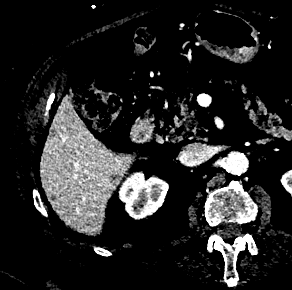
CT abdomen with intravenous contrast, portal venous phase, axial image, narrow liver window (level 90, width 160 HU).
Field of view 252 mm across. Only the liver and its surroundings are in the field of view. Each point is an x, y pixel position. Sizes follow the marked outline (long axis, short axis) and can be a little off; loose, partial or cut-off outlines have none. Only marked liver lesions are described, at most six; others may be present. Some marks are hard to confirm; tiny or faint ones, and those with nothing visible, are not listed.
A hypoattenuating lesion is seen in the right hepatic lobe; it measures about 6 mm on this slice. At this size it is too small to characterize. Location on the image: (112, 177).